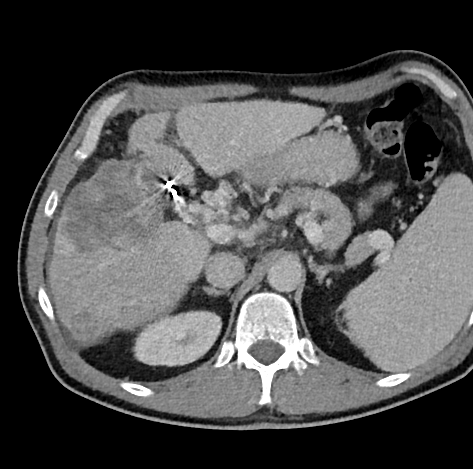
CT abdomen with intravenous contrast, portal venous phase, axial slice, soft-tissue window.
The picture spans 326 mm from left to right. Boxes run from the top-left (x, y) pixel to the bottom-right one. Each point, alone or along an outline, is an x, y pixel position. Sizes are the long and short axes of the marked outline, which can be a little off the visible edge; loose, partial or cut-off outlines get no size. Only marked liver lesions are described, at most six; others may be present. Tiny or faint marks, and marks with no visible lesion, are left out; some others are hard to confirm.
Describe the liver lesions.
Two marked liver lesions are seen on this slice. (1) 7.4 x 6.1 cm poorly enhancing, hypoattenuating mass lesion in the right hepatic lobe, subcapsular, within (63, 161) to (160, 252). (2) Hypoattenuating focal lesion, in the right lobe, at (88, 325). It is larger on the slices above.
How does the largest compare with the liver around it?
Lesion 1 is hypoattenuating to the liver parenchyma by about 30 HU (50 versus 80 HU).